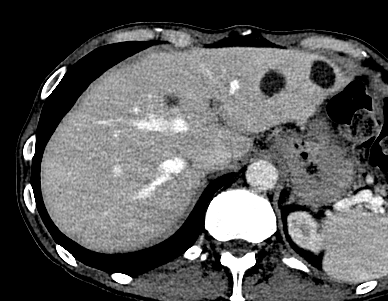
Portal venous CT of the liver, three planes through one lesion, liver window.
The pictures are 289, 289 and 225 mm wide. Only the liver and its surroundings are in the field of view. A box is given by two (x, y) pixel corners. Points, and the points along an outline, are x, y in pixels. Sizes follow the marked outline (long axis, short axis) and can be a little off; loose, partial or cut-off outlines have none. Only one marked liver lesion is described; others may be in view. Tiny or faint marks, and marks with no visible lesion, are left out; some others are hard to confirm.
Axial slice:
Rounded hypoattenuating focal lesion in the left liver lobe, about 2.4 x 2.1 cm. It measures about 10 HU against about 105 HU in the liver around it. Its margin is well defined. It lies within (309, 60)-(336, 88).
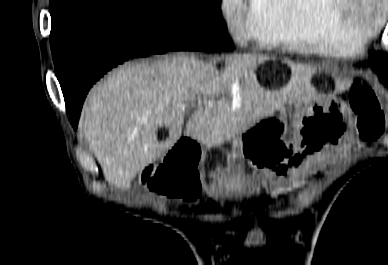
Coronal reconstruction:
2.0 x 2.0 cm. It lies within (309, 70)-(335, 96).
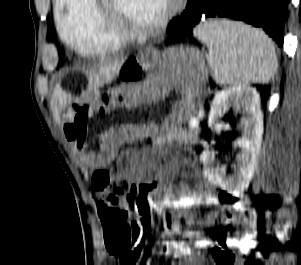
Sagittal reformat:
2.2 x 2.0 cm. It lies within (59, 70)-(88, 96).
IMPRESSION: The lesion has a longest axial diameter of 24 mm over all slices, spans 20 mm from top to bottom and holds about 4.2 mL.